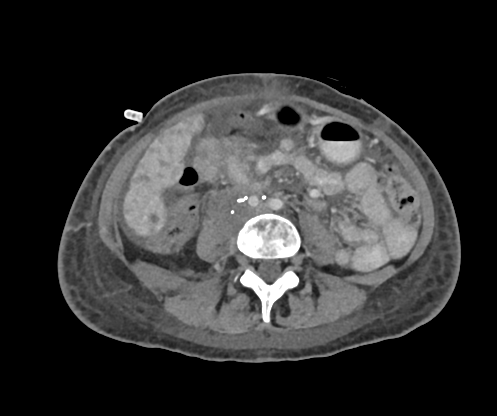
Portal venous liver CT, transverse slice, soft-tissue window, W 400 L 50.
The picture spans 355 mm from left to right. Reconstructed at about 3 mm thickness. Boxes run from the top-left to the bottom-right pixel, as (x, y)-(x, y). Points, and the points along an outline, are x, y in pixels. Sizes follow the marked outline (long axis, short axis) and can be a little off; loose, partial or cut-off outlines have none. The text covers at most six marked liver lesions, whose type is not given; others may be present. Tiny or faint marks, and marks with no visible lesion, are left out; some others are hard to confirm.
At least two marked liver lesions are seen on this slice. (1) Hypoattenuating, poorly enhancing lesion in the right hepatic lobe, at (143, 177). It is larger on the slices above. (2) Hypoattenuating lesion, 4 mm, in the right liver lobe, outline (152, 216) (155, 216) (156, 219) (152, 219). Lesion 2 is too small to characterize. Lesion 1's attenuation is about 55 HU; the adjacent liver is about 100 HU.